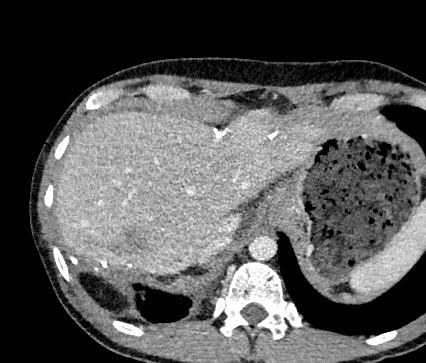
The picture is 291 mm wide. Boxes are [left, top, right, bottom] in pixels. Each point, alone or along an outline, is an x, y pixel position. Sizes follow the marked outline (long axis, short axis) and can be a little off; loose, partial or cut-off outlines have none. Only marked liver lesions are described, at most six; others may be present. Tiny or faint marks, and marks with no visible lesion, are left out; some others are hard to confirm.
Portal venous abdominal CT, axial image, soft-tissue window, W 350 L 50.
Findings: This slice shows a hypoattenuating lesion in the right lobe, toward the back, about 24 x 18 mm. It is hypoattenuating to the liver parenchyma by about 45 HU (70 versus 115 HU). Position: [113, 229, 147, 254].
Summary: Hypoattenuating lesion in the right lobe, up to 2.4 cm here.